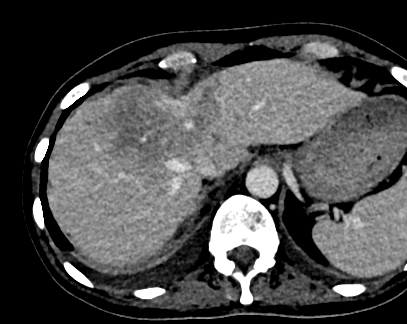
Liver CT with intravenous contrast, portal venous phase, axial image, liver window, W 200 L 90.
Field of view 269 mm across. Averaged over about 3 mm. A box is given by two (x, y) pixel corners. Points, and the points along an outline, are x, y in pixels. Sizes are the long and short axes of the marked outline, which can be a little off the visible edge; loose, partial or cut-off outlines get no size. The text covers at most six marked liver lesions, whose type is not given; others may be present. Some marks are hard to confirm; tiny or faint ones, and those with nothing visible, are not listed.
This slice shows a large hypoattenuating mass lesion mainly in the right lobe. It is hypoattenuating to the liver parenchyma by about 20 HU (80 versus 100 HU). It may consist of adjoining lesions. It lies at (141, 127).